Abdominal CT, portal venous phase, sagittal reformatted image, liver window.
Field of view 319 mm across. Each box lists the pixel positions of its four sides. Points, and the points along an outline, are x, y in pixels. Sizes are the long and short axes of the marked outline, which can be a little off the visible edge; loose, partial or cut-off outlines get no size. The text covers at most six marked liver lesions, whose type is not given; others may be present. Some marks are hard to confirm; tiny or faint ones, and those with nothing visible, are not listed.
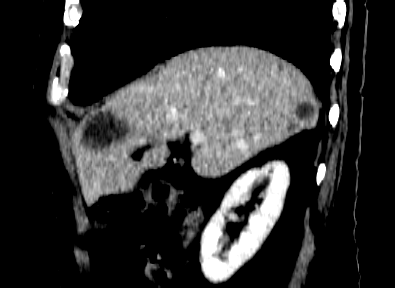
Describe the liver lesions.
Two marked liver lesions are seen on this plane. (1) 41 by 34 mm hypoattenuating lesion in the liver, within left=82, top=111, right=130, bottom=150. (2) Rounded hypoattenuating lesion, 19 by 17 mm, in the right liver lobe, posteriorly, within left=295, top=99, right=315, bottom=120.
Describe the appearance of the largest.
Lesion 1 is hypoattenuating to the liver parenchyma by about 60 HU (20 versus 80 HU).